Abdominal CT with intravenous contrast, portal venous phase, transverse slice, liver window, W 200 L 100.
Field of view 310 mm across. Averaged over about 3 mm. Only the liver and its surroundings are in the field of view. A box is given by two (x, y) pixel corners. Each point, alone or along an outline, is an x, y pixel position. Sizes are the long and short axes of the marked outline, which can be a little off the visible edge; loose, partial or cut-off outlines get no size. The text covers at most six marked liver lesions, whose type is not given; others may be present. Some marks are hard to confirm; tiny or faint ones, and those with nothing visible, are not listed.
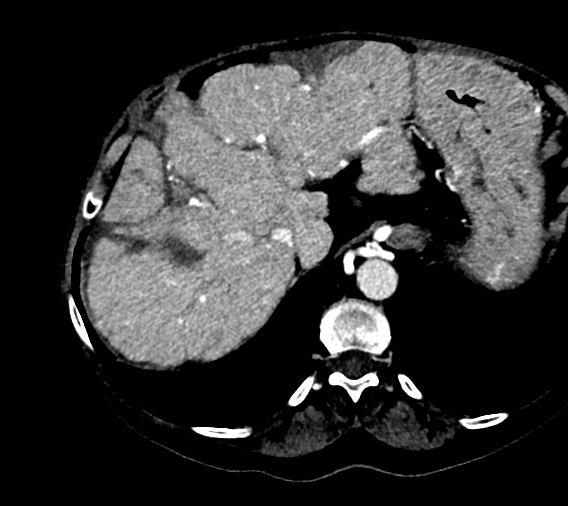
Findings: An ovoid hypoattenuating, poorly enhancing lesion is seen in the right hepatic lobe. It is larger on the slices above. Its attenuation is about 50 HU; the adjacent liver is about 120 HU. It lies at (181, 253).
IMPRESSION: Ovoid hypoattenuating, poorly enhancing lesion in the right hepatic lobe.